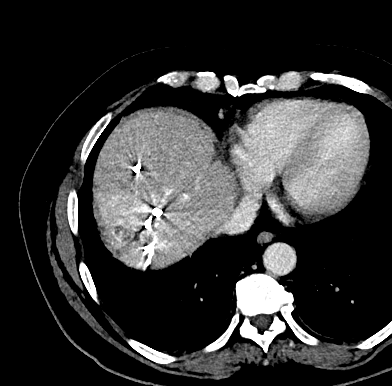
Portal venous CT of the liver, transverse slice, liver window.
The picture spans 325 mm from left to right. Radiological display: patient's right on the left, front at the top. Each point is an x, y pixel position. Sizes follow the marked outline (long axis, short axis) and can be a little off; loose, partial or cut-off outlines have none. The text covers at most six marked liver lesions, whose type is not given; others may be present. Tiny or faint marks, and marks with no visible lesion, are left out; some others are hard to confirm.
On this image: There is a hypoattenuating lesion in the right hepatic lobe. This slice passes near its upper end. Its attenuation is about 80 HU; the adjacent liver is about 105 HU. It lies at (131, 238).
IMPRESSION: Hypoattenuating lesion in the right hepatic lobe on this slice.